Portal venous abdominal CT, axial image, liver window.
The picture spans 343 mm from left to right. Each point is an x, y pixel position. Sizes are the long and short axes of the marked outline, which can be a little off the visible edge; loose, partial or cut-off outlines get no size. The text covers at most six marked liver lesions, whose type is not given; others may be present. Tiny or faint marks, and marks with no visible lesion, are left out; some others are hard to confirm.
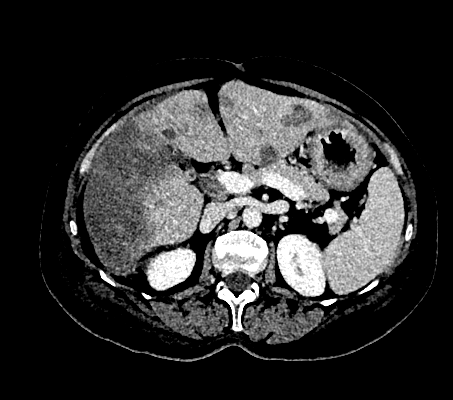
There are at least six marked areas on this slice; they are parts of at least five liver lesions. (1a) Poorly enhancing, hypoattenuating part, 111 x 55 mm overall, mainly in the right lobe, subcapsular, at (118, 219). (2) Ovoid hypoattenuating, poorly enhancing lesion, 22 x 16 mm, in the left liver lobe, at (300, 115). (3) Round hypoattenuating, poorly enhancing focal lesion, 17 x 15 mm, in the left lobe, at (269, 155). (1b) 10 x 10 mm round hypoattenuating part in the liver, at (168, 135). (4) Hypoattenuating lesion, in the left lobe, at (202, 111). (5) Faintly hypoattenuating lesion in the left lobe, at (334, 116). Part 1a is hypoattenuating to the liver parenchyma by about 35 HU (35 versus 70 HU). It may consist of adjoining lesions.